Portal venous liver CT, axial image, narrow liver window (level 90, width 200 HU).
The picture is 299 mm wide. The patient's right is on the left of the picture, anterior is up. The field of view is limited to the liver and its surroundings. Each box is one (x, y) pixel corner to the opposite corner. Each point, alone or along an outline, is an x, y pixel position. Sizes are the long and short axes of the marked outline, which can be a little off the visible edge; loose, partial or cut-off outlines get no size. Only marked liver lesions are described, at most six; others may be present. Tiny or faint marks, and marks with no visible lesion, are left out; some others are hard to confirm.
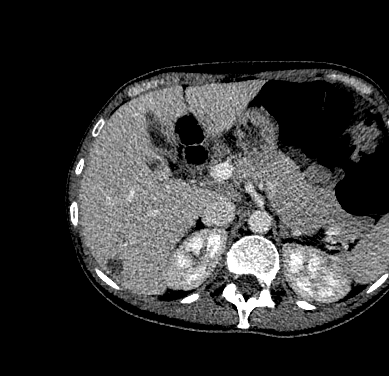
Two focal liver lesions are marked on this slice. (1) Rounded hypoattenuating, poorly enhancing lesion, 15 x 15 mm, in the right hepatic lobe, posteriorly, within (105, 257) to (123, 275). (2) 11 x 10 mm rounded hypoattenuating, poorly enhancing focal lesion in the right lobe, within (147, 158) to (160, 170). Lesion 1 measures about 45 HU against about 100 HU in the liver around it. Its margin is well defined.